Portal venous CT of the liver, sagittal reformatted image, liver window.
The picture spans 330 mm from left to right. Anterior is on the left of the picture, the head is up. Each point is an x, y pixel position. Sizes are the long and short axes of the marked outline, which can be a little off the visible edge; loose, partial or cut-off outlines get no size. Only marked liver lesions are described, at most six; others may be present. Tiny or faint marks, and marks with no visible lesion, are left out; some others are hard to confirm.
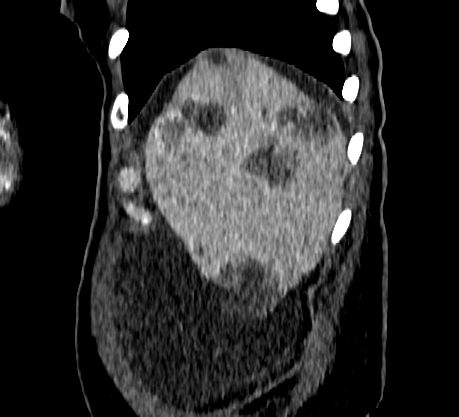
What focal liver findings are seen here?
There are six marked areas on this plane; they are parts of four liver lesions. (1) Hypoattenuating lesion, 51 by 44 mm, in the right liver lobe, at (251, 289). (2a) Hypoattenuating part in the right liver lobe, toward the back, at (314, 120). (3a) Lobulated hypoattenuating part, in the right lobe, at (200, 119). Only its margin lies in this plane. (2b) 41 by 37 mm hypoattenuating part in the right liver lobe, at (277, 165). (3b) Hypoattenuating, poorly enhancing part in the right lobe, at (216, 56). This plane passes near its edge. (4) 8 by 6 mm hypoattenuating focal lesion in the right liver lobe, at (200, 250). At this size, lesion 4 is too small to characterize.
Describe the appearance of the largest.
Lesion 1 measures about 40 HU against about 100 HU in the liver around it. It is partially enhancing, ranging from about 20 to 75 HU.